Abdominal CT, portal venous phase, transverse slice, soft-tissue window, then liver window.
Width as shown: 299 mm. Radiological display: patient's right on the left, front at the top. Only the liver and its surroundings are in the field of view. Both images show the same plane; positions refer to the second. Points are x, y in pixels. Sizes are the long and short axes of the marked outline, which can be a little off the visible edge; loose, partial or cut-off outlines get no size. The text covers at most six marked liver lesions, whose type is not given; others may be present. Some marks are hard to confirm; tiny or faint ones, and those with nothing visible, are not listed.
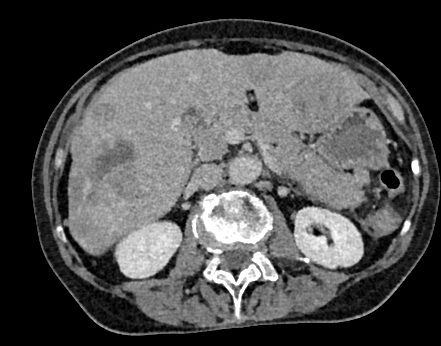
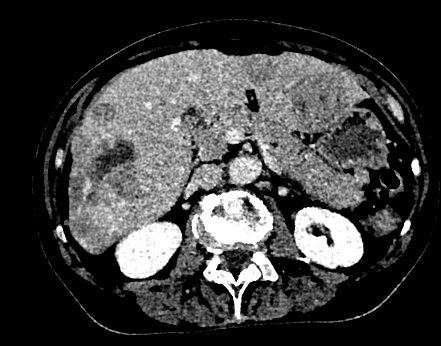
- Findings: There are at least five marked areas on this slice; they are parts of at least two liver lesions. (1) Round faintly hypoattenuating mass lesion, 4.3 x 4.1 cm, in the left liver lobe, at (319, 102). (2a) Hypoattenuating part in the right liver lobe, at (113, 162). It is larger on the slices above. (2b) Hypoattenuating part, in the right lobe, anteriorly, at (104, 112). It is larger on the slices above. (2c) Hypoattenuating part, in the right liver lobe, at (82, 229). It is larger on the slices above. (2d) Hypoattenuating part in the right hepatic lobe, at (76, 189). It is larger on the slices above.
- Appearance: Lesion 1 measures about 75 HU against about 90 HU in the liver around it.
- Impression: Multiple liver lesions in both lobes. All are hypoattenuating to the liver.